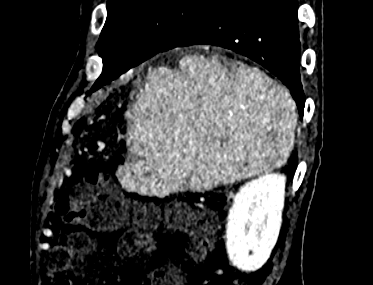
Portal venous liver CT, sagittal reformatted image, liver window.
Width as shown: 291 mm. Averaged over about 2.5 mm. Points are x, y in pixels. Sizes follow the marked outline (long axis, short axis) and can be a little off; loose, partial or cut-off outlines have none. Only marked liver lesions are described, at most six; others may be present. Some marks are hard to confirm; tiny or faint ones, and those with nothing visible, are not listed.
FINDINGS: No marked lesion here. The liver measures about 110 HU.